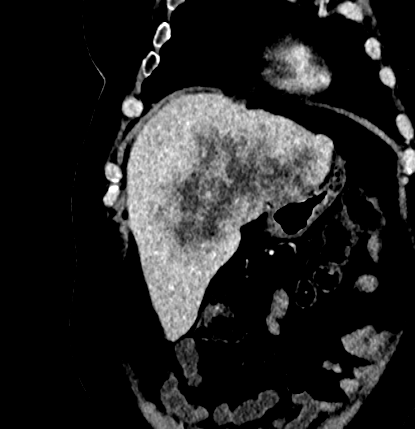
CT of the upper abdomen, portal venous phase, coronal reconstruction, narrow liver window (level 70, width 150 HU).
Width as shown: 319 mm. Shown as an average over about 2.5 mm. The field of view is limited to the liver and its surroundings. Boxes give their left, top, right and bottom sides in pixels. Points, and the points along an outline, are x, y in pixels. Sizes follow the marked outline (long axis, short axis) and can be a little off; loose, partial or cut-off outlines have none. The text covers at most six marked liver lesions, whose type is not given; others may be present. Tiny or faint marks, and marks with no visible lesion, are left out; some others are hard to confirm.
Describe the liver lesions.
Large lobulated hypoattenuating mass in the left hepatic lobe.
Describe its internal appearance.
It is hypoattenuating to the liver parenchyma by about 45 HU (55 versus 100 HU). It enhances only in part, measuring from about 30 to 90 HU. Its outline is notched, as when neighboring lesions touch.
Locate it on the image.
Location on the image: (229, 174).